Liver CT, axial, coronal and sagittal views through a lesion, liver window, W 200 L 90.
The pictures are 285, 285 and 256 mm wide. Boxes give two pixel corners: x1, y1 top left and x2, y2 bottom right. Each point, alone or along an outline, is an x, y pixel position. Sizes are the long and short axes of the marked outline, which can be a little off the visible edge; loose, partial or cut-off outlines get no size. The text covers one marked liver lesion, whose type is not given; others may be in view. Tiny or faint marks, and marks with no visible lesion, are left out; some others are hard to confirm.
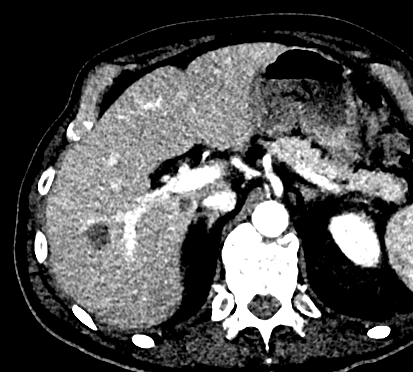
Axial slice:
This slice shows a rounded hypoattenuating lesion in the right hepatic lobe, about 18 x 17 mm. It measures about 55 HU against about 120 HU in the liver around it. Its margin is well defined. Location on the image: x1=86 y1=223 x2=109 y2=248.
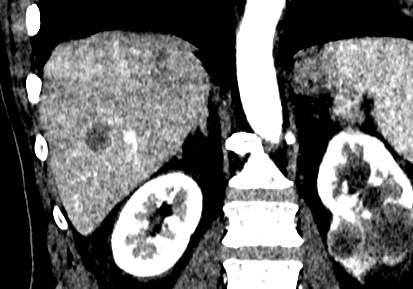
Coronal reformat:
19 x 16 mm. Location on the image: x1=86 y1=125 x2=109 y2=151.
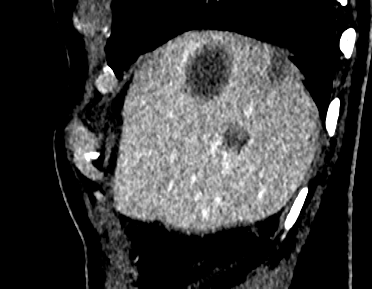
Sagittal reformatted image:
19 x 18 mm. Its bounding box is x1=223 y1=125 x2=248 y2=151.
Conclusion: The lesion is 1.7 x 1.8 x 1.9 cm in extent (transverse x anteroposterior x craniocaudal), about 2.7 mL.